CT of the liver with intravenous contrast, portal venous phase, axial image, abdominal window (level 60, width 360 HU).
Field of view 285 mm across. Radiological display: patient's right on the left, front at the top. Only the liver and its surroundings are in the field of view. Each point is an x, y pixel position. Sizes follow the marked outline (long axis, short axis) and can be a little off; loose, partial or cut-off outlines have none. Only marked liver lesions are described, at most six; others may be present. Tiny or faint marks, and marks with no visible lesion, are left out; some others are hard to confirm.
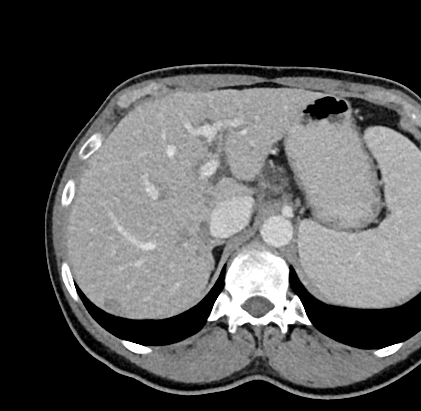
FINDINGS: A rounded hypoattenuating lesion is seen in the right lobe, posteriorly, abutting the liver capsule; it measures about 11 x 10 mm on this slice. It measures about 75 HU against about 105 HU in the liver around it. It lies at (111, 305).
Summary: Rounded hypoattenuating lesion, 1.1 cm, in the right lobe.